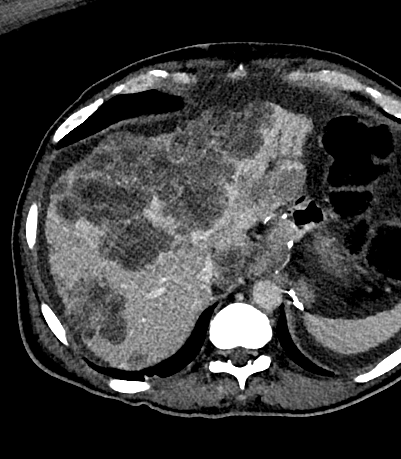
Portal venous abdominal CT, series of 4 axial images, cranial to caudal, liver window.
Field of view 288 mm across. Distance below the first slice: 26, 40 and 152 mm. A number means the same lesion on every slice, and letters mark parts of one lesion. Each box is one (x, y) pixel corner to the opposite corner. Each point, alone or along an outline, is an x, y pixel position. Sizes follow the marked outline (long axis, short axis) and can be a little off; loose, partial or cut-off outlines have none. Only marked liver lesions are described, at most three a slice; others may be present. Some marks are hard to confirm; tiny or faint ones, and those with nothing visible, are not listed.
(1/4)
There are four marked areas on this slice; they are parts of three liver lesions. (1a) Large hypoattenuating part in the liver, at (193, 181). (2) 5.4 x 4.4 cm poorly enhancing, hypoattenuating mass in the right lobe, toward the back, within (66, 279) to (126, 343). (1b) Hypoattenuating, poorly enhancing part, 2.9 x 2.1 cm, in the liver, within (214, 248) to (242, 285). Part 1a measures about 55 HU against about 105 HU in the liver around it. It enhances only in part, measuring from about 30 to 90 HU.
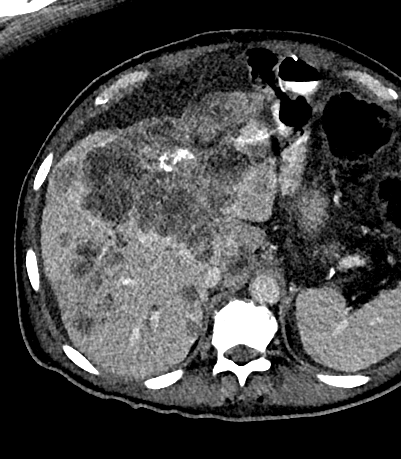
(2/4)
There are eight marked areas on this slice; they are parts of five liver lesions. (1a) Large lobulated hypoattenuating part in the liver, at (119, 185). (2a) Hypoattenuating part in the right hepatic lobe, at (90, 262). (1b) 2.6 x 2.3 cm rounded hypoattenuating part in the liver, within (217, 247) to (251, 277). Part 1a is hypoattenuating to the liver parenchyma by about 40 HU (65 versus 105 HU). It is partially enhancing, ranging from about 30 to 95 HU.
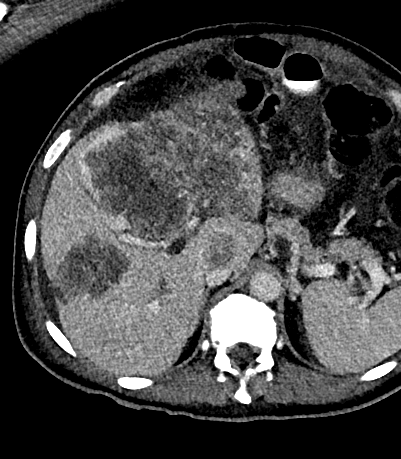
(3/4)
This slice shows three marked areas, which belong to two liver lesions. (1a) Hypoattenuating, poorly enhancing part, 12.3 x 10.8 cm, in the liver, within (86, 94) to (248, 236). (2) Hypoattenuating, poorly enhancing mass, 5.8 x 4.1 cm, in the right hepatic lobe, within (54, 235) to (128, 302). (1b) Hypoattenuating part, 2.6 x 2.2 cm, in the liver, within (204, 233) to (235, 267). Part 1a is hypoattenuating to the liver parenchyma by about 40 HU (60 versus 100 HU).
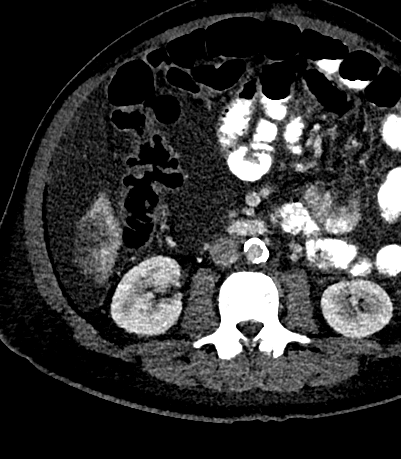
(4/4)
(3) Ovoid poorly enhancing, hypoattenuating lesion in the right liver lobe, about 3.7 x 2.7 cm. Its attenuation is about 50 HU; the adjacent liver is about 90 HU. It lies within (73, 218) to (111, 269).
IMPRESSION: Marked liver lesions in both lobes, with areas that join one another between slices.